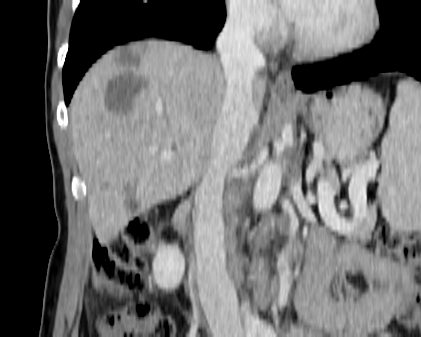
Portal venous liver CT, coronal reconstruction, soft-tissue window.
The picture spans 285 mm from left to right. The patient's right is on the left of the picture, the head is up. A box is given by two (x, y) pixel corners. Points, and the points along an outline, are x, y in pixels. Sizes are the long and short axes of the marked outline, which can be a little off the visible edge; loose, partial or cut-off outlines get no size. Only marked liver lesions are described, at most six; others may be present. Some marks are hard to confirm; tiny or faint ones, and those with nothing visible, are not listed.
{"findings": "Two focal liver lesions are marked on this plane. (1) Lobulated hypoattenuating mass lesion in the right hepatic lobe, subcapsular, 50 by 24 mm overall, outline (121, 44) (138, 44) (141, 49) (136, 74) (141, 75) (144, 83) (132, 110) (127, 114) (114, 114) (105, 106) (103, 89) (112, 75) (120, 74) (114, 53). (2) Poorly enhancing, hypoattenuating lesion, in the right lobe, at (132, 204).", "appearance": "Lesion 1 is hypoattenuating to the liver parenchyma by about 65 HU (45 versus 110 HU). It enhances only in part, measuring from about 30 to 80 HU. It could be a cluster of lesions or two adjacent lesions that have merged.", "impression": "Two liver lesions in the right lobe, the largest 5.0 cm on this plane."}